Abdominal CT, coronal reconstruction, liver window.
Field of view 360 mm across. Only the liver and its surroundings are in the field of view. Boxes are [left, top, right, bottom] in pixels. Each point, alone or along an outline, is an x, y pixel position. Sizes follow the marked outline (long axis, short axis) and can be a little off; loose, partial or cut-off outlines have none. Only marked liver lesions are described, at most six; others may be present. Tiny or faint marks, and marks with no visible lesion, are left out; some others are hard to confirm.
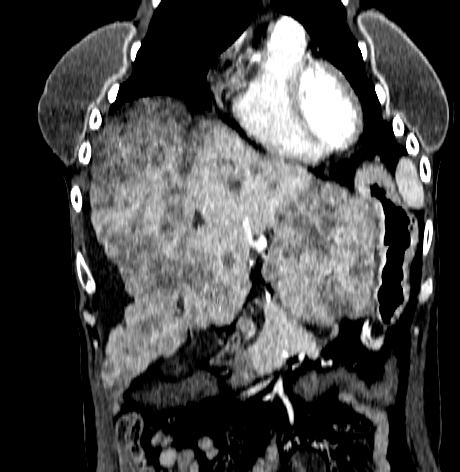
This plane shows eight marked areas, which belong to six liver lesions. (1) Large hypoattenuating lesion, mostly in the right hepatic lobe, at (151, 244). (2a) Large lobulated hypoattenuating part, in the left hepatic lobe, at (306, 226). (2b) 36 by 31 mm hypoattenuating part in the left lobe, outline 326,278 337,278 338,281 347,283 348,286 354,286 354,288 357,289 360,295 358,300 355,301 351,316 331,318 326,313 324,306 320,303 318,293 318,286 325,281. (2c) Hypoattenuating part in the left hepatic lobe, at (361, 269). (3) Rounded hypoattenuating lesion, 17 by 15 mm, in the left lobe, outline 230,174 241,174 242,176 241,188 239,193 230,193 225,188 225,179. (4) Hypoattenuating lesion, 14 by 10 mm, in the liver, outline 227,253 233,255 234,258 233,265 232,267 229,267 228,270 226,267 222,265 223,255 226,255. Lesion 1's attenuation is about 80 HU; the adjacent liver is about 100 HU. It is heterogeneous, ranging from about 50 to 110 HU. It may consist of adjoining lesions.